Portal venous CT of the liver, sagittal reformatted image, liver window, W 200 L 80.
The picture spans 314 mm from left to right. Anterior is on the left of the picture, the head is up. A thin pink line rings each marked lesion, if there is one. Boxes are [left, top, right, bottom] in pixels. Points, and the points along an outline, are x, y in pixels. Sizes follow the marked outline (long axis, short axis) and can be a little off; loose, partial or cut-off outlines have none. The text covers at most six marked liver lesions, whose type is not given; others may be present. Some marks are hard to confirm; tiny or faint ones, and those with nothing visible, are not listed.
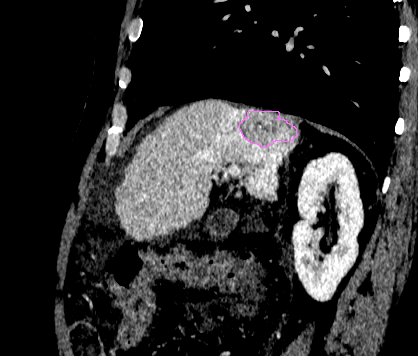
Description: This plane shows a hypoattenuating lesion in the liver, subcapsular, about 42 by 26 mm. It measures about 100 HU against about 125 HU in the liver around it. It enhances unevenly, from about 65 to 130 HU.
Impression: Hypoattenuating lesion, 4.2 cm, in the liver.